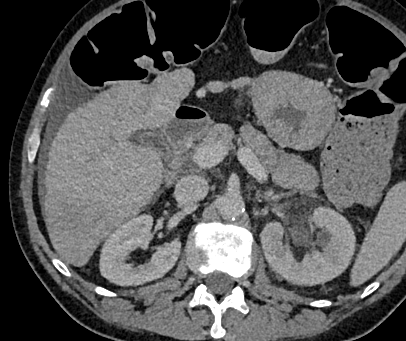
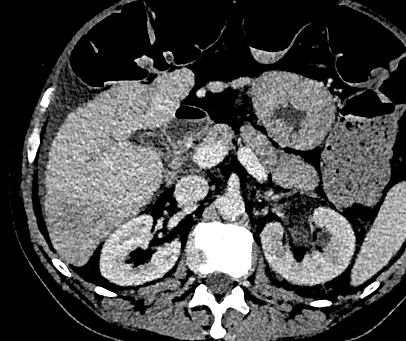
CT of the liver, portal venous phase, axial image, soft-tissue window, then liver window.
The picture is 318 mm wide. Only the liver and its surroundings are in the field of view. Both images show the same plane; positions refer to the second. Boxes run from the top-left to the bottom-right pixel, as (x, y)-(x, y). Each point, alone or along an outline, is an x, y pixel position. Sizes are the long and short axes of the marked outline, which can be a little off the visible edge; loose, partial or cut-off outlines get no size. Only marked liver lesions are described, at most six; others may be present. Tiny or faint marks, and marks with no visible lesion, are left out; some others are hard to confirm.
{"findings": "Slightly hypoattenuating lesion in the right lobe.", "appearance": "Its attenuation is about 50 HU; the adjacent liver is about 60 HU.", "position": "(73, 216).", "impression": "Slightly hypoattenuating lesion in the right lobe."}